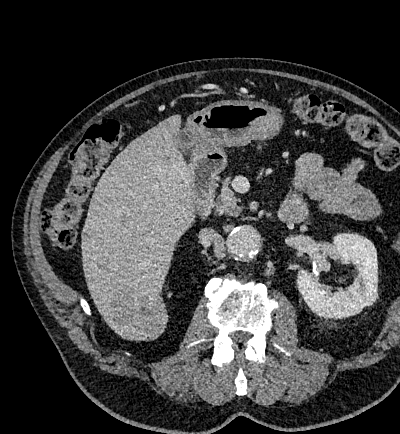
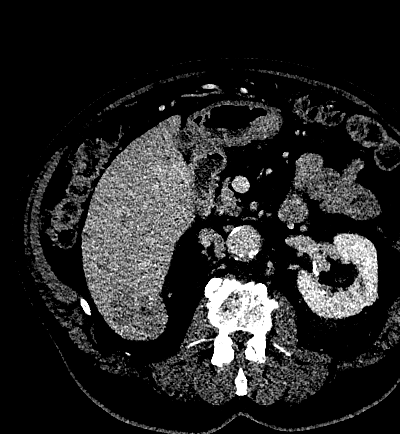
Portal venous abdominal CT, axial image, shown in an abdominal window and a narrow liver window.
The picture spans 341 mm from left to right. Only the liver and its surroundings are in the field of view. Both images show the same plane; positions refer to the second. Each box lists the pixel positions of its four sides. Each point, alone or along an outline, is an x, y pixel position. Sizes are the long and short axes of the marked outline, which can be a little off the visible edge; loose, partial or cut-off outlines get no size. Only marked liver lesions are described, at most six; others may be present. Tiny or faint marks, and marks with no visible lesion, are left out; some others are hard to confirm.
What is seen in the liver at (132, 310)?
Oval hypoattenuating lesion in the right liver lobe, toward the back. This slice passes near its lower end. Its attenuation is about 70 HU; the adjacent liver is about 90 HU.
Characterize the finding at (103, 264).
Hypoattenuating lesion in the right liver lobe. It is larger on the slices above. Its attenuation is about 70 HU; the adjacent liver is about 95 HU.
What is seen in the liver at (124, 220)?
Hypoattenuating lesion in the right hepatic lobe. This slice passes near its lower end.